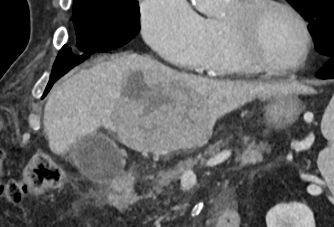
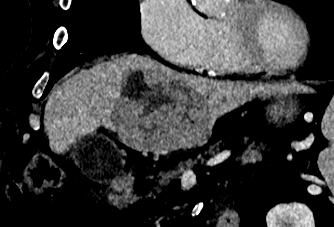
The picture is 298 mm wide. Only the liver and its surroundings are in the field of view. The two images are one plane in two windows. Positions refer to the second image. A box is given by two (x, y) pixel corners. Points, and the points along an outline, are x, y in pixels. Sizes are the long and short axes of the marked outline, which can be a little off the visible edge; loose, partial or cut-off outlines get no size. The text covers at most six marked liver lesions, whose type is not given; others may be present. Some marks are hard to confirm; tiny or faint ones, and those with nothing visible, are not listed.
Portal venous abdominal CT, coronal reformatted image, shown in an abdominal window and a narrow liver window.
{"findings": "This plane shows a round hypoattenuating mass in the liver, about 92 x 77 mm.", "appearance": "It is hypoattenuating to the liver parenchyma by about 25 HU (75 versus 100 HU). It enhances only in part, measuring from about 30 to 95 HU.", "position": "Its bounding box is (111, 68)-(211, 154).", "impression": "Round hypoattenuating mass in the liver, 9.2 cm on this plane."}